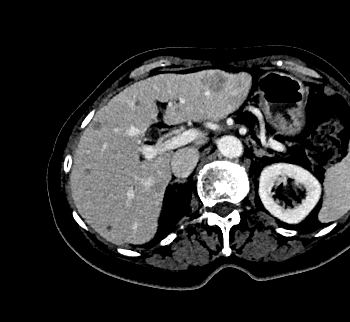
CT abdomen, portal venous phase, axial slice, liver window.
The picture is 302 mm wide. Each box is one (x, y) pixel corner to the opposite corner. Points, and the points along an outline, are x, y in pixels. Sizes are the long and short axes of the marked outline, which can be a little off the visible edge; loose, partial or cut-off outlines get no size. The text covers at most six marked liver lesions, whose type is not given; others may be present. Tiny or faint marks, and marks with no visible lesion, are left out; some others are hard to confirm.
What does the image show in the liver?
This slice shows four marked liver lesions. (1) 22 by 18 mm rounded hypoattenuating focal lesion in the left liver lobe, outline 213,72 219,72 223,74 226,79 224,87 220,91 217,92 211,91 208,89 202,81 203,77 206,74. (2) Hypoattenuating focal lesion, 6 mm, in the right liver lobe, within (94, 122) to (100, 128). (3) 5 mm hypoattenuating lesion in the right hepatic lobe, posteriorly, within (107, 225) to (111, 230). (4) Hypoattenuating focal lesion, 4 mm, in the right liver lobe, outline 86,169 88,169 89,172 86,172 85,171. At this size, lesions 2, 3 and 4 are too small to characterize.
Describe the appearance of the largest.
Lesion 1 is hypoattenuating to the liver parenchyma by about 25 HU (100 versus 125 HU).